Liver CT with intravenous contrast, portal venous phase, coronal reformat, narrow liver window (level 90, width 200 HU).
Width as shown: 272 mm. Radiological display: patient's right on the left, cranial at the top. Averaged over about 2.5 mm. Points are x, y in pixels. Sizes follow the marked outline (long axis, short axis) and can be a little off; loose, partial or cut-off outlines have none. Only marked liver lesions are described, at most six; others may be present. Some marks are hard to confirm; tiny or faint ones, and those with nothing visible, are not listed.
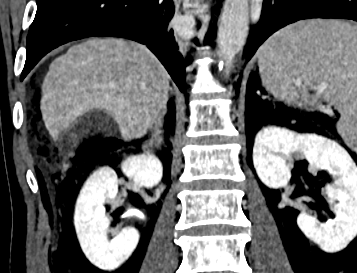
FINDINGS: There is a hypoattenuating mass in the right hepatic lobe, subcapsular. It measures about 40 HU against about 115 HU in the liver around it. Its attenuation is heterogeneous. Position: (94, 127).
IMPRESSION: Hypoattenuating mass in the right hepatic lobe.